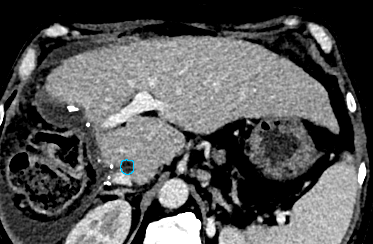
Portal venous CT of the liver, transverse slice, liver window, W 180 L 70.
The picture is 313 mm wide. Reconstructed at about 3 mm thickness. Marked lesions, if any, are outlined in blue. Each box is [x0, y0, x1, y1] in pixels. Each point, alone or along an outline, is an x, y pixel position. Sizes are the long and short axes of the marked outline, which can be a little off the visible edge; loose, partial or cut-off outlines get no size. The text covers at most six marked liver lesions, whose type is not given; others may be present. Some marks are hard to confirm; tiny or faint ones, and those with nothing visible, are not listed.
On this image: There is a hypoattenuating focal lesion in the liver, measuring about 1.1 x 1.1 cm. It measures about 10 HU against about 90 HU in the liver around it. Its margin is well defined.
IMPRESSION: Hypoattenuating focal lesion in the liver, up to 1.1 cm here.